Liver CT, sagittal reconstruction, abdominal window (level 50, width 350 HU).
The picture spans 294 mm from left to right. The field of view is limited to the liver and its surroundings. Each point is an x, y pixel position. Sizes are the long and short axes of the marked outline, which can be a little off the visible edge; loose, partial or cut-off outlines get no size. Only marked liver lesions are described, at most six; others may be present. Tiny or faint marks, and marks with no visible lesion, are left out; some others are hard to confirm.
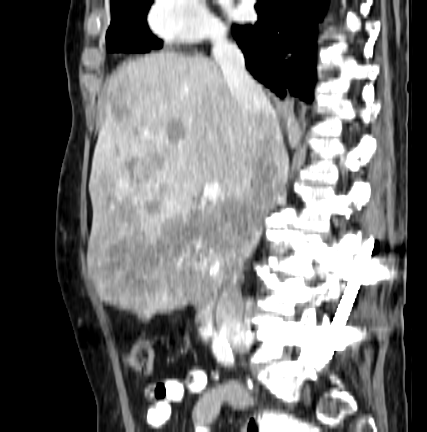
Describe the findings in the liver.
There are six marked areas on this plane; they are parts of two liver lesions. (1a) Large hypoattenuating part, in the liver, at (193, 254). (1b) Hypoattenuating part, in the left lobe, at (139, 168). (1c) Hypoattenuating part in the left liver lobe, at (121, 109). (1d) Oval hypoattenuating part, 16 x 12 mm, in the left liver lobe, at (175, 128). (2) Rounded hypoattenuating focal lesion, 12 x 11 mm, in the left lobe, at (152, 207). (1e) Hypoattenuating part, in the left hepatic lobe, at (107, 183).
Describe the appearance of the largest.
Part 1a's attenuation is about 90 HU; the adjacent liver is about 130 HU. Its attenuation is heterogeneous, from about 60 to 135 HU. Its outline is notched, as when neighboring lesions touch.